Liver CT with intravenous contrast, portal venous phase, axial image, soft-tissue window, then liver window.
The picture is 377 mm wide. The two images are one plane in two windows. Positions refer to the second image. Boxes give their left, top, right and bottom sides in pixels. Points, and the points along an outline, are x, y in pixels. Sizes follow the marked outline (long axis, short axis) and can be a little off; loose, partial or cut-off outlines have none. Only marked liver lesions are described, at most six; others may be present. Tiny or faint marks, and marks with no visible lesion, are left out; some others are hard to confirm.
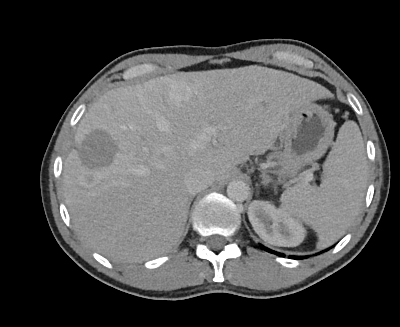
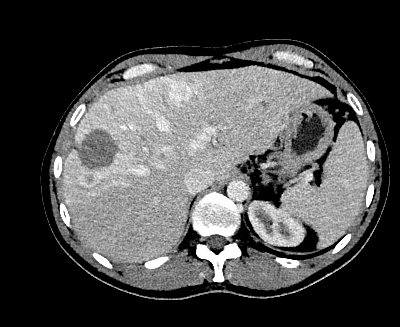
{"findings": "Three marked liver lesions are seen on this slice. (1) 38 x 34 mm round hypoattenuating, poorly enhancing mass in the right lobe, outline (96, 129) (105, 131) (110, 136) (116, 146) (116, 151) (112, 161) (108, 165) (97, 168) (89, 168) (82, 163) (79, 157) (79, 147) (85, 136) (91, 131). (2) Hypoattenuating focal lesion in the right hepatic lobe, at (89, 179). It is larger on the slices below. (3) Hypoattenuating lesion in the left hepatic lobe, at (263, 102).", "appearance": "Lesion 1's attenuation is about 50 HU; the adjacent liver is about 95 HU.", "impression": "Multiple liver lesions in both lobes, up to 3.8 cm here. All are hypoattenuating to the liver."}